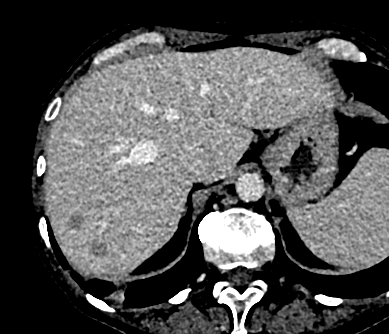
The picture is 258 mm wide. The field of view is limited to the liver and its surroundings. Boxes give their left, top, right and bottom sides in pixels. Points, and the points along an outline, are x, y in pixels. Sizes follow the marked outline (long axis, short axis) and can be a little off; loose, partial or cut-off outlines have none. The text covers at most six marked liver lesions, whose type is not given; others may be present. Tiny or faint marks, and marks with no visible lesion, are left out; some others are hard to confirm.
CT of the upper abdomen, portal venous phase, axial image, liver window, W 160 L 80.
On this image: This slice shows two marked liver lesions. (1) Rounded hypoattenuating focal lesion, 12 x 11 mm, in the right lobe, posteriorly, within left=90, top=240, right=107, bottom=256. (2) 11 x 10 mm round hypoattenuating focal lesion in the right hepatic lobe, toward the back, within left=68, top=215, right=83, bottom=228. Lesion 1's attenuation is about 70 HU; the adjacent liver is about 95 HU.
Conclusion: Multiple liver lesions in the right lobe, up to 1.2 cm here.